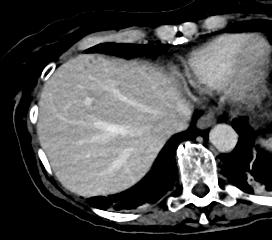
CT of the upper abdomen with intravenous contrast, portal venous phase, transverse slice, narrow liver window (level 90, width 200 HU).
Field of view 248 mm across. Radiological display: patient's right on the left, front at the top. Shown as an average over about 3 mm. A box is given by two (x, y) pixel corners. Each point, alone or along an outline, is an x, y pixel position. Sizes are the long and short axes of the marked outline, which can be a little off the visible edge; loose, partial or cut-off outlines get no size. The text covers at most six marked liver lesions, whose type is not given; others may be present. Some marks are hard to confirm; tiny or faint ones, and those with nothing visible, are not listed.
{"findings": "This slice shows at least two marked liver lesions. (1) Hypoattenuating focal lesion, 4 mm, in the right lobe, anteriorly, within (89, 60)-(91, 63). (2) Hypoattenuating lesion, 3 mm, in the right lobe, anteriorly, within (94, 57)-(96, 59). Both are too small to characterize.", "impression": "Multiple liver lesions in the right lobe, up to 4 mm here."}